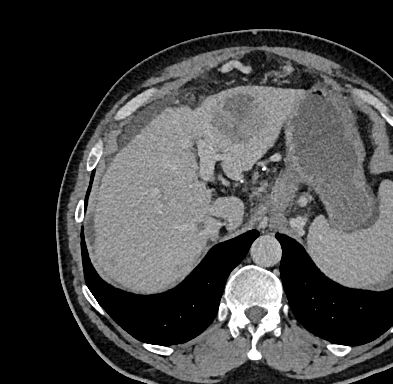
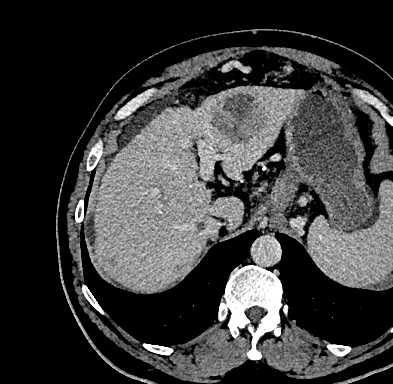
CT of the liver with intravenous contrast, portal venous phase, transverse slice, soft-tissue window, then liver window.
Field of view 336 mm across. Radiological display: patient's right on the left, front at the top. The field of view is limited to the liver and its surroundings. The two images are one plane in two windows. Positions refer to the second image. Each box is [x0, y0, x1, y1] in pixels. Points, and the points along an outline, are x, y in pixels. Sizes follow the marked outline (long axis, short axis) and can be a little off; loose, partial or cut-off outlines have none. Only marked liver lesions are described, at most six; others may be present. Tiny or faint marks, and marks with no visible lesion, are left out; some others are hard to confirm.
FINDINGS: This slice shows two marked liver lesions. (1) 4.7 x 4.2 cm rounded hypoattenuating, poorly enhancing lesion in the left hepatic lobe, within [211, 93, 265, 142]. (2) 0.4 cm hypoattenuating lesion in the right hepatic lobe, within [177, 266, 180, 269]. Lesion 2 is too small to characterize. Lesion 1 is hypoattenuating to the liver parenchyma by about 35 HU (50 versus 85 HU).
Summary: Two liver lesions in both lobes, the largest 4.7 cm on this slice.